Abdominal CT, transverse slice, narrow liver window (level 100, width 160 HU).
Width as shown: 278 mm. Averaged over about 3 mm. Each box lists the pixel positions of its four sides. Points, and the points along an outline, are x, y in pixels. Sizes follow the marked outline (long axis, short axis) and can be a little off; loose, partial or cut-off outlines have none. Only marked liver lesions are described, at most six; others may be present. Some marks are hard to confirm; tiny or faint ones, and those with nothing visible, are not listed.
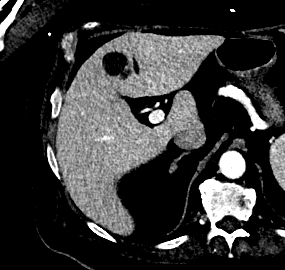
{"findings": "This slice shows a hypoattenuating focal lesion in the right hepatic lobe, anteriorly, about 30 by 24 mm.", "appearance": "It is well defined.", "position": "It lies within left=103, top=52, right=130, bottom=78.", "impression": "Hypoattenuating focal lesion, 3.0 cm, in the right hepatic lobe."}